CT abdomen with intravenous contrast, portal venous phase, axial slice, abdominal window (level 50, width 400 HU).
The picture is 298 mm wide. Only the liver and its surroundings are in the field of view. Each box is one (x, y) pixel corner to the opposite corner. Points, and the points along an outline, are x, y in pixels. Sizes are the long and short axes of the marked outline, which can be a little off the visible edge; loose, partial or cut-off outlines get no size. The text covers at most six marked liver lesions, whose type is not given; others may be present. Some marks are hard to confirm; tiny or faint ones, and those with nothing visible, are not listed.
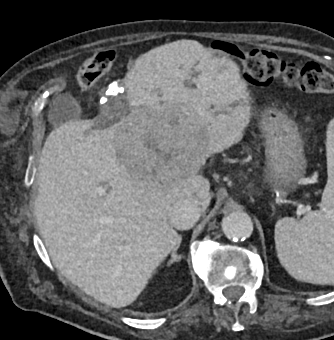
Findings: There is a large hypoattenuating lesion in the liver. Its attenuation is about 75 HU; the adjacent liver is about 100 HU. Its attenuation is heterogeneous, from about 30 to 95 HU. It contains markedly hyperattenuating material (over 500 HU) at (107, 92). It lies at (161, 147).
IMPRESSION: Large hypoattenuating lesion in the liver.